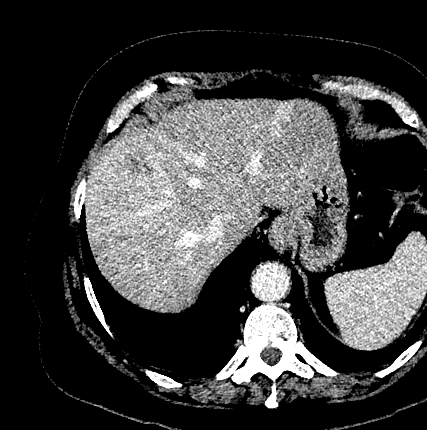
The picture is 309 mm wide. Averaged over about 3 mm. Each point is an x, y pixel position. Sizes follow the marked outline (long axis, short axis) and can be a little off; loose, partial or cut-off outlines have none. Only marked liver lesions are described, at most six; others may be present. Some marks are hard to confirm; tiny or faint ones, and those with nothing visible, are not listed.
Liver CT, portal venous phase, transverse slice, liver window.
Findings: There is an ovoid hypoattenuating lesion mostly in the right hepatic lobe, measuring about 21 x 15 mm. Its attenuation is about 60 HU; the adjacent liver is about 85 HU. It lies at (136, 165).
Impression: Ovoid hypoattenuating lesion, 2.1 cm, mostly in the right hepatic lobe.